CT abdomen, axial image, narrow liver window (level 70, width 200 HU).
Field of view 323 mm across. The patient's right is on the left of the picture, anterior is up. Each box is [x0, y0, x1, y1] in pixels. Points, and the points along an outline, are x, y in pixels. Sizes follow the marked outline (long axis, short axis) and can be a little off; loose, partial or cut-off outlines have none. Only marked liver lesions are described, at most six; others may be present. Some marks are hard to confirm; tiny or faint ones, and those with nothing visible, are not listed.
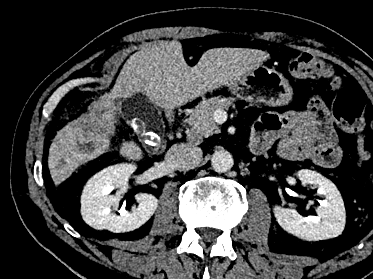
Description: This slice shows two marked liver lesions. (1) Faintly hypoattenuating mass in the right liver lobe, subcapsular, at (91, 130). (2) Hypoattenuating focal lesion in the right hepatic lobe, at (61, 162). It is larger on the slices below. Lesion 1 is hypoattenuating to the liver parenchyma by about 15 HU (65 versus 80 HU).
Impression: Two liver lesions in the right lobe on this slice.